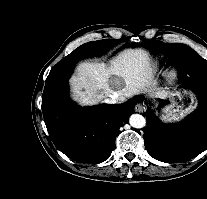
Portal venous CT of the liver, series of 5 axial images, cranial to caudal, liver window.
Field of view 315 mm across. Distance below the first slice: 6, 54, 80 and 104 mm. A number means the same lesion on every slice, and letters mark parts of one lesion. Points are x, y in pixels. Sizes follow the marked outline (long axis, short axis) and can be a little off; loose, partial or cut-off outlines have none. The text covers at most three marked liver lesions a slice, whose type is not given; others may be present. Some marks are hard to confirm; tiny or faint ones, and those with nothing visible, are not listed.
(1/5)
(1) A rounded hypoattenuating lesion is seen mainly in the left lobe; it measures about 2.9 x 2.5 cm on this slice. It is hypoattenuating to the liver parenchyma by about 35 HU (85 versus 120 HU).
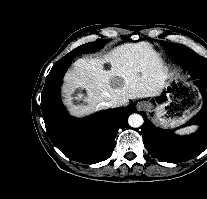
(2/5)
This slice shows four marked liver lesions. (2) Rounded hypoattenuating mass, 3.0 x 2.9 cm, mainly in the right lobe, at (79, 97). (1) 2.4 x 2.0 cm hypoattenuating lesion mostly in the left hepatic lobe, at (116, 82). (3) 1.4 x 1.3 cm rounded hypoattenuating, poorly enhancing lesion in the left liver lobe, at (107, 66). Lesion 2 is hypoattenuating to the liver parenchyma by about 40 HU (70 versus 110 HU).
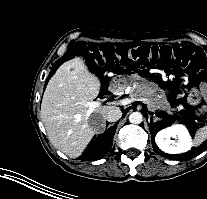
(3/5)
This slice shows two marked liver lesions. (4) 3.3 x 2.7 cm hypoattenuating lesion in the right hepatic lobe, at (96, 122). (5) Hypoattenuating lesion, in the right hepatic lobe, toward the front, at (71, 69). Lesion 4's attenuation is about 70 HU; the adjacent liver is about 110 HU.
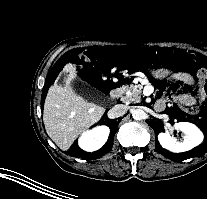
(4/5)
(6) An ovoid hypoattenuating focal lesion is seen in the right liver lobe; it measures about 2.4 x 1.7 cm on this slice. It measures about 65 HU against about 115 HU in the liver around it.
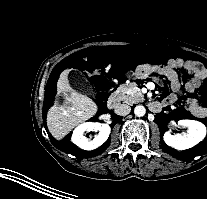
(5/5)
(7) There is a poorly enhancing, hypoattenuating lesion in the right hepatic lobe. Its attenuation is about 55 HU; the adjacent liver is about 110 HU. Its outline is notched, as when neighboring lesions touch. Position: (60, 100).
Summary: More than 15 liver lesions are marked in the scan in both lobes. The largest is 2.7 x 3.2 x 3.0 cm in extent (transverse x anteroposterior x craniocaudal), about 12 mL.